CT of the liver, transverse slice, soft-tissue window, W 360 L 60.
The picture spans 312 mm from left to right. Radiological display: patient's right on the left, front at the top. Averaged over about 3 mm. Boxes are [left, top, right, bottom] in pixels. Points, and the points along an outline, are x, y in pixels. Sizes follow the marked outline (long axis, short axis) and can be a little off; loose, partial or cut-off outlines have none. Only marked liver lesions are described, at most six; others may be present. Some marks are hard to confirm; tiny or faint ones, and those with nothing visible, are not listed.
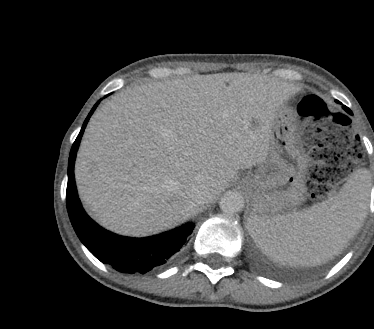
{"findings": "At least two marked liver lesions are seen on this slice. (1) 1.0 x 1.0 cm round hypoattenuating focal lesion in the left lobe, within [250, 118, 261, 129]. (2) 0.4 cm hypoattenuating lesion in the left liver lobe, within [225, 81, 229, 85]. Lesion 2 is too small to characterize.", "appearance": "Lesion 1's attenuation is about 55 HU; the adjacent liver is about 90 HU.", "impression": "Multiple liver lesions in the left lobe, up to 1.0 cm here."}